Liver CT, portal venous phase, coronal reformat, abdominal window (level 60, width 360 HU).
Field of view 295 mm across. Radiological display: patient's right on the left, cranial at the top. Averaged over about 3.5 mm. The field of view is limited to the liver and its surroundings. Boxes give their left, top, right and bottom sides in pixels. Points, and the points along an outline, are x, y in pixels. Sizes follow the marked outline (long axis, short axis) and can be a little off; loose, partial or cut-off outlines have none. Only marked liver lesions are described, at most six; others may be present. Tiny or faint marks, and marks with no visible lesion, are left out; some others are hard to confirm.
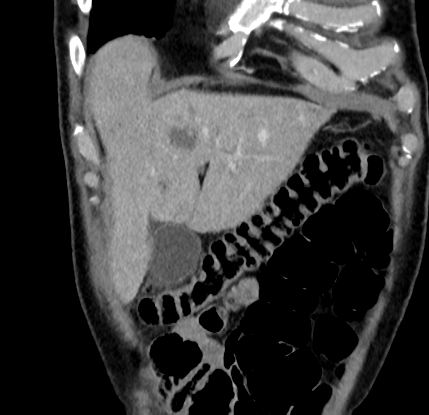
Description: Two marked liver lesions are seen on this plane. (1) Poorly enhancing, hypoattenuating lesion, 22 by 18 mm, in the liver, outline (176, 125) (189, 125) (195, 129) (196, 143) (193, 149) (179, 149) (170, 143) (168, 132) (170, 128) (175, 127). (2) 8 by 6 mm hypoattenuating lesion in the liver, outline (160, 180) (163, 180) (167, 183) (167, 188) (165, 190) (162, 190) (158, 184). At this size, lesion 2 is too small to characterize. Lesion 1 is hypoattenuating to the liver parenchyma by about 60 HU (40 versus 100 HU).
Summary: Two liver lesions, the largest 2.2 cm on this plane.